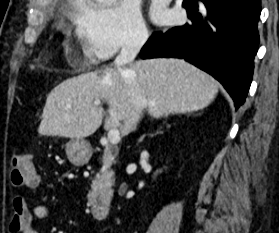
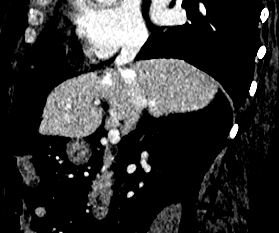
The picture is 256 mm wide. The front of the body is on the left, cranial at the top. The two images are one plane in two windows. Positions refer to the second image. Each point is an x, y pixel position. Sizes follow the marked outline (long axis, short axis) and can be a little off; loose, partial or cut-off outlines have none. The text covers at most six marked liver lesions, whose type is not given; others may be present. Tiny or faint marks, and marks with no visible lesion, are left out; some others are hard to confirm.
CT of the upper abdomen, portal venous phase, sagittal reconstruction, soft-tissue window, then liver window.
Findings: A hypoattenuating lesion is seen in the liver; it measures about 8 mm on this plane. It is too small to characterize. It lies at (100, 73).
Summary: Hypoattenuating lesion in the liver, 8 mm on this plane.